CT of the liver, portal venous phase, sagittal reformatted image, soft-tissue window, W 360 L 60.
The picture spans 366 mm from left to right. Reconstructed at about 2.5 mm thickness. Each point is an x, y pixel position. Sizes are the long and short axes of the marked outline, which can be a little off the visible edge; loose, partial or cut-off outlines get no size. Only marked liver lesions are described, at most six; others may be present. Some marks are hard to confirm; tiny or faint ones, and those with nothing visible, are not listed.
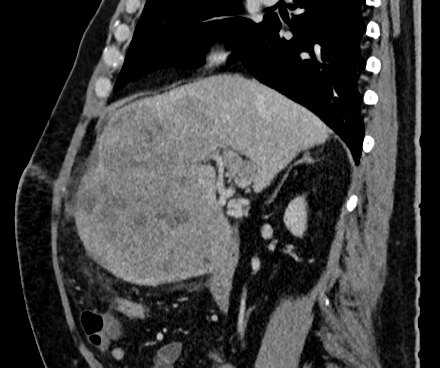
Findings: There is a large lobulated hypoattenuating lesion in the liver, abutting the liver capsule. It is hypoattenuating to the liver parenchyma by about 25 HU (65 versus 90 HU). Its outline is notched, as when neighboring lesions touch. Location on the image: (149, 224).
IMPRESSION: Large lobulated hypoattenuating lesion in the liver on this plane.